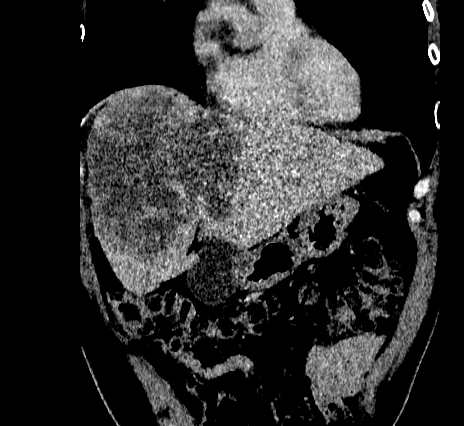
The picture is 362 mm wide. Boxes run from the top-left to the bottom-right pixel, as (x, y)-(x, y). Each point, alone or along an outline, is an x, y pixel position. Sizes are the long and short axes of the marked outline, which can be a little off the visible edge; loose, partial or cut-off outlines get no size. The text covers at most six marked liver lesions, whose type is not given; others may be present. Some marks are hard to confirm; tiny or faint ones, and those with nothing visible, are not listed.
Liver CT, coronal reconstruction, liver window.
There is a large hypoattenuating mass lesion mostly in the right hepatic lobe. Its attenuation is about 40 HU; the adjacent liver is about 75 HU. Location on the image: (178, 161).